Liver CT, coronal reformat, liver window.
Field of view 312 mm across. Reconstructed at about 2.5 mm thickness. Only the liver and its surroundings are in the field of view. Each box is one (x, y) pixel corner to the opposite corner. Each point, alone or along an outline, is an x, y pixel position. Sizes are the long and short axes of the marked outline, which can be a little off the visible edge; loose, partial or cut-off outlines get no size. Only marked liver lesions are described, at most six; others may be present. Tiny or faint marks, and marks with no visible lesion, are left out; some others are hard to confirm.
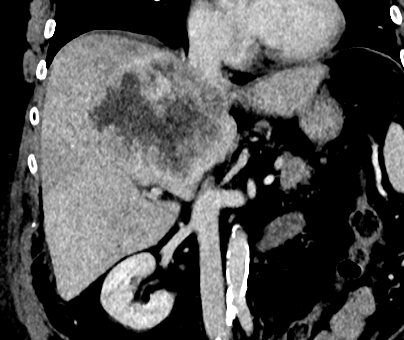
FINDINGS: There is a large hypoattenuating mass in the liver. Its attenuation is about 50 HU; the adjacent liver is about 95 HU. It is heterogeneous, ranging from about 20 to 85 HU. It lies at (169, 124).
IMPRESSION: Large hypoattenuating mass in the liver on this plane.